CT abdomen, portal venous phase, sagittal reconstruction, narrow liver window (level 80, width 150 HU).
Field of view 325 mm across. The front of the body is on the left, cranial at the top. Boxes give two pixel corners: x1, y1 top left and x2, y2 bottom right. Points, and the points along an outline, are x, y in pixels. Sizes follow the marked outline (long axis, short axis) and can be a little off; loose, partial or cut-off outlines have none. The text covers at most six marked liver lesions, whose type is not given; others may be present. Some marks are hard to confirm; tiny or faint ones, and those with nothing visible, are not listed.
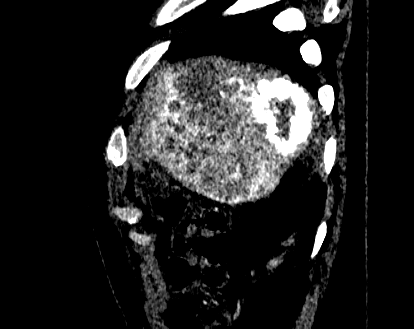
Large heterogeneous lesion in the right liver lobe, subcapsular. It contains markedly hyperattenuating material (over 500 HU) at (300, 126). It lies at (239, 124).